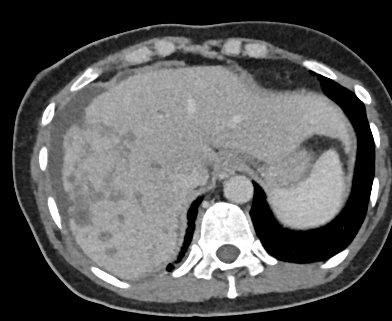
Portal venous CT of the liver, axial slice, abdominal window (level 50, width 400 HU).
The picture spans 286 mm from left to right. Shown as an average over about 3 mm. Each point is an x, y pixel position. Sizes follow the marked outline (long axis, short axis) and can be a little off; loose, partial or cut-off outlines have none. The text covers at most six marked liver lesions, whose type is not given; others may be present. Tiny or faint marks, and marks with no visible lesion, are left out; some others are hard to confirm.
Findings: This slice shows at least eight marked areas, which belong to at least five liver lesions. (1a) Large hypoattenuating part, in the right hepatic lobe, at (81, 177). (1b) Hypoattenuating part in the right lobe, at (121, 144). (2) 8 mm hypoattenuating focal lesion in the right liver lobe, toward the back, at (112, 251). (3) 8 mm hypoattenuating lesion in the right lobe, posteriorly, at (105, 236). (1c) Hypoattenuating part, in the right hepatic lobe, at (122, 196). (1d) Hypoattenuating part in the right liver lobe, at (138, 203). Lesions 2 and 3 are too small to characterize. Part 1a's attenuation is about 65 HU; the adjacent liver is about 100 HU. It is partially enhancing, ranging from about 30 to 105 HU. It may consist of adjoining lesions.
Impression: Multiple liver lesions in the right lobe. All are hypoattenuating to the liver.